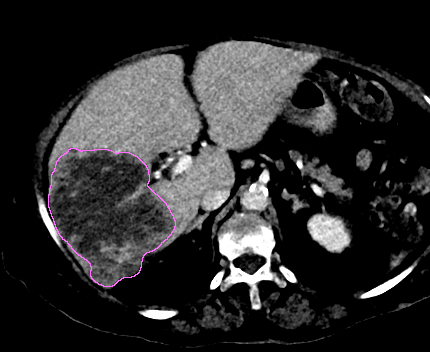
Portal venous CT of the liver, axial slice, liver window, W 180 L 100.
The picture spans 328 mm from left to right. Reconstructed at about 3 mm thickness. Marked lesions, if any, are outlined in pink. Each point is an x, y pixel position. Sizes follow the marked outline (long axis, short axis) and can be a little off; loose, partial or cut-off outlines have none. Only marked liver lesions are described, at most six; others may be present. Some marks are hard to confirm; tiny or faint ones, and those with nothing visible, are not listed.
Description: There is a hypoattenuating mass in the right liver lobe, measuring about 108 by 84 mm. It is hypoattenuating to the liver parenchyma by about 65 HU (45 versus 110 HU). It enhances only in part, measuring from about 30 to 85 HU.
IMPRESSION: Hypoattenuating mass in the right liver lobe, 10.8 cm on this slice.